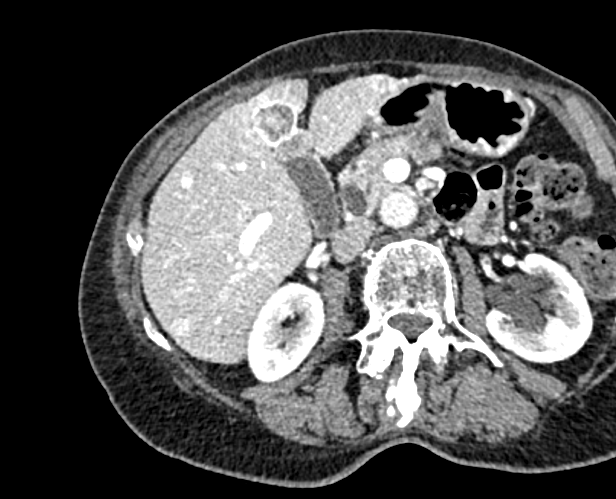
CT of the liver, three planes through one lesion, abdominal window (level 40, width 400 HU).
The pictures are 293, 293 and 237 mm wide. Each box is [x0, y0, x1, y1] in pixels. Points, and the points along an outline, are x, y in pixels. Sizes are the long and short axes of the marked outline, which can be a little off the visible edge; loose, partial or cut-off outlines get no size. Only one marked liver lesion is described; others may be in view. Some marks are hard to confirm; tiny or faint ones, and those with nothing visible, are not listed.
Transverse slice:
Hypoattenuating focal lesion in the liver, about 18 x 17 mm. It measures about 120 HU against about 170 HU in the liver around it. Outline: 271,105 284,106 292,114 290,131 278,138 269,137 259,126 259,110.
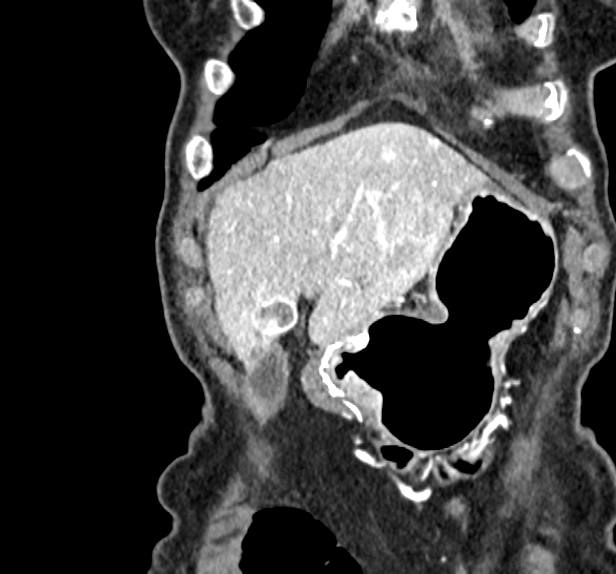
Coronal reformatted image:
Position: (271, 320).
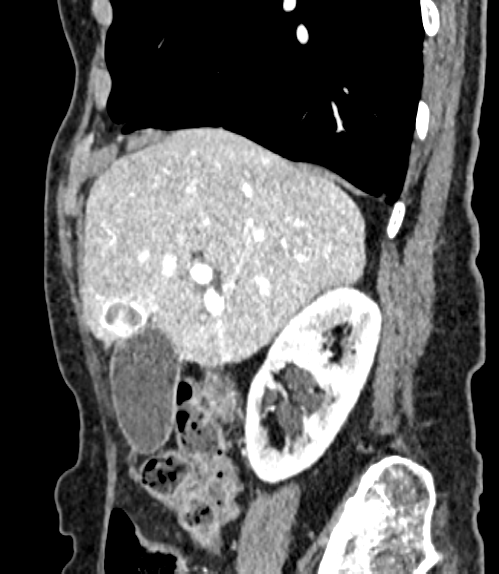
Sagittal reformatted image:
Position: (121, 319).
Summary: Hypoattenuating focal lesion in the liver.